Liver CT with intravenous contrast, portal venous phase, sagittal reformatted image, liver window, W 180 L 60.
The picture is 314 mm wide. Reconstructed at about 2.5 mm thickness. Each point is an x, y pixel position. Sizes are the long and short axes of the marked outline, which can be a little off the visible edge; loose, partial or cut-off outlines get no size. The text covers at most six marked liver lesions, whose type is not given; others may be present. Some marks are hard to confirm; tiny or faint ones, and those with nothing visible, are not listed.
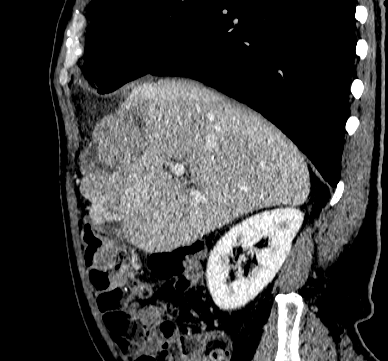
FINDINGS: This plane shows a large mildly hypoattenuating lesion in the liver. Its attenuation is about 60 HU; the adjacent liver is about 75 HU. It lies at (122, 135).
IMPRESSION: Large mildly hypoattenuating lesion in the liver.